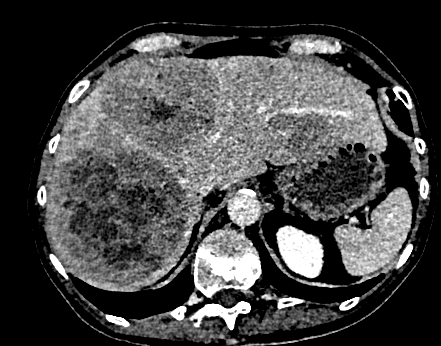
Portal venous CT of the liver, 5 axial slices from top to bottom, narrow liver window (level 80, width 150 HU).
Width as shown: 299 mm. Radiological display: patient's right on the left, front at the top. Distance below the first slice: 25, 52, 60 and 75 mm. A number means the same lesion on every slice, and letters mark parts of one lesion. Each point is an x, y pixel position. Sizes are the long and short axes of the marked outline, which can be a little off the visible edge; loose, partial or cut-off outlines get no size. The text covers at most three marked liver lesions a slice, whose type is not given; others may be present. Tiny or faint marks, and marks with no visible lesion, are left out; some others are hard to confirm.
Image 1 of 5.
This slice shows at least three marked areas, which belong to at least two liver lesions. (1a) Rounded poorly enhancing, hypoattenuating part, 96 x 86 mm, mainly in the right lobe, at (126, 214). (1b) 88 x 69 mm slightly hypoattenuating part in the liver, at (169, 105). (2) 46 x 33 mm hypoattenuating lesion in the left hepatic lobe, at (310, 135). Part 1a's attenuation is about 50 HU; the adjacent liver is about 85 HU.
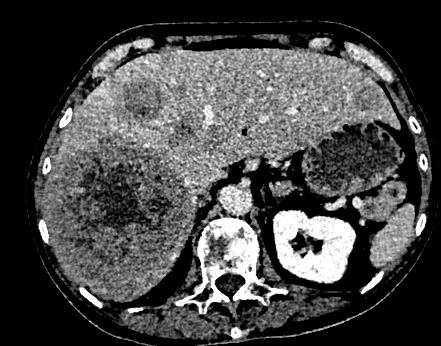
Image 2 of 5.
There are at least five marked areas on this slice; they are parts of at least three liver lesions. (1a) Large hypoattenuating part, mainly in the right lobe, at (119, 207). (1b) Round hypoattenuating part, 34 x 31 mm, in the liver, at (142, 101). (1c) 23 x 17 mm oval hypoattenuating part in the liver, at (185, 130). Part 1a is hypoattenuating to the liver parenchyma by about 25 HU (55 versus 80 HU). It is partially enhancing, ranging from about 15 to 80 HU.
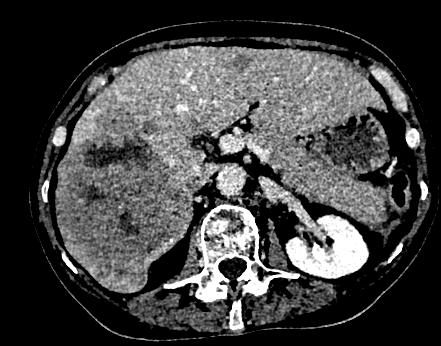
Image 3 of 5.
Two marked liver lesions are seen on this slice. (1) Large lobulated hypoattenuating lesion, mostly in the right hepatic lobe, at (128, 208). (3) Hypoattenuating lesion, 13 x 12 mm, in the left hepatic lobe, at (242, 60). Lesion 1 is hypoattenuating to the liver parenchyma by about 25 HU (65 versus 90 HU). It is partially enhancing, ranging from about 25 to 85 HU.
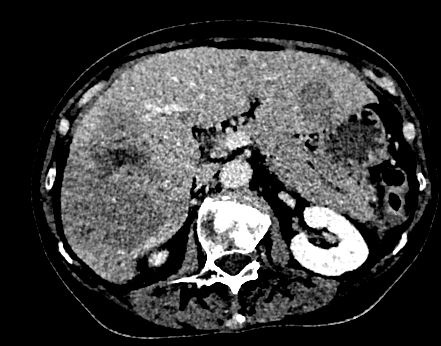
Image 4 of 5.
At least three marked liver lesions are seen on this slice. (1) Large hypoattenuating mass lesion mainly in the right lobe, at (128, 209). (4) Ovoid hypoattenuating lesion, 34 x 26 mm, in the left lobe, at (317, 104). (3) Hypoattenuating lesion, 9 mm, in the left lobe, at (242, 60). Lesion 1 measures about 65 HU against about 90 HU in the liver around it. It may consist of adjoining lesions.
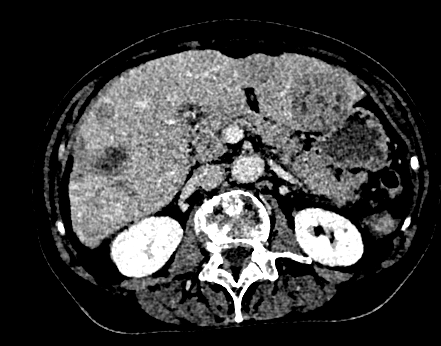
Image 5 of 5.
This slice shows four marked areas, which belong to three liver lesions. (4) 44 x 41 mm mildly hypoattenuating mass lesion in the left hepatic lobe, at (319, 100). (1a) Poorly enhancing, hypoattenuating part, in the right liver lobe, at (112, 160). This slice passes near its lower end. (5) Rounded slightly hypoattenuating lesion, 21 x 19 mm, in the left hepatic lobe, abutting the liver capsule, at (258, 69). Lesion 4 measures about 75 HU against about 90 HU in the liver around it.
Impression: Seven marked liver lesions are seen on these slices in both lobes.